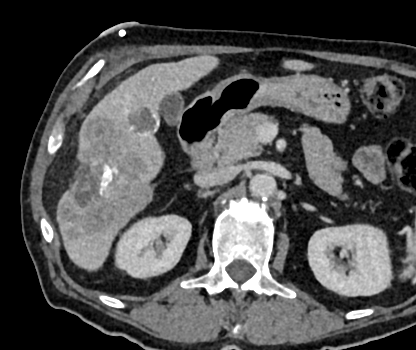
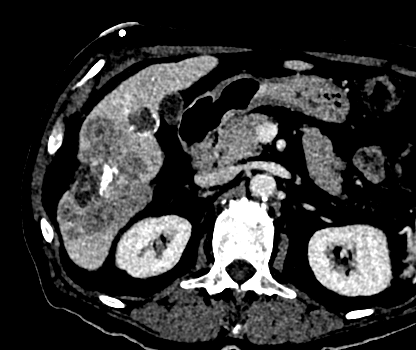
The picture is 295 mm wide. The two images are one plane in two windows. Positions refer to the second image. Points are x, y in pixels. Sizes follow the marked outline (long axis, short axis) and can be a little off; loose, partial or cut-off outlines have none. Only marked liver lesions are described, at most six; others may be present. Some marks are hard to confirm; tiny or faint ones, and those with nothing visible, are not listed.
CT abdomen with intravenous contrast, portal venous phase, axial image, shown in an abdominal window and a narrow liver window.
On this image: Lobulated hypoattenuating lesion in the right liver lobe, subcapsular, about 10.8 x 5.7 cm overall. It is hypoattenuating to the liver parenchyma by about 30 HU (80 versus 110 HU). Its attenuation is heterogeneous, from about 35 to 115 HU. It may consist of adjoining lesions.
Conclusion: Lobulated hypoattenuating lesion in the right liver lobe, 10.8 cm on this slice.